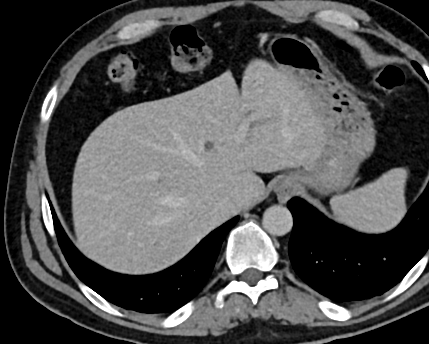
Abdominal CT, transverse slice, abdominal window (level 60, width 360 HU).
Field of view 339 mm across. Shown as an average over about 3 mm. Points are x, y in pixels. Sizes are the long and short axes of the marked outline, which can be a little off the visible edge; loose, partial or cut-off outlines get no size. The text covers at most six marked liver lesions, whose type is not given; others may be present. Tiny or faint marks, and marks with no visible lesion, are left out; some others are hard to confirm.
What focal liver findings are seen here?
This slice shows a hypoattenuating focal lesion in the liver, about 9 mm. At this size it is too small to characterize.
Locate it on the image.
It lies at (208, 145).